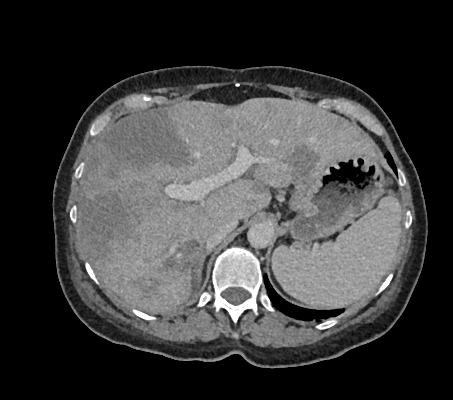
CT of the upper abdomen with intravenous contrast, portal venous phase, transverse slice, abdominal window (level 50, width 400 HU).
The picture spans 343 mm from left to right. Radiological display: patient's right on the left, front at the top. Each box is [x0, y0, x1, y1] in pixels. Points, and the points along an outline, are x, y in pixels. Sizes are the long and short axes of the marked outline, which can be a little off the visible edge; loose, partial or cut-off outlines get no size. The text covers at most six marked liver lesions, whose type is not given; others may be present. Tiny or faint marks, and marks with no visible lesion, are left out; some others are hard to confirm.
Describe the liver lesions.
This slice shows at least six marked areas, which belong to at least four liver lesions. (1a) Hypoattenuating, poorly enhancing part, 80 x 46 mm, in the liver, within [86, 110, 190, 180]. (1b) Large hypoattenuating part, in the right liver lobe, at (108, 220). (1c) 35 x 22 mm oval hypoattenuating part in the liver, within [162, 239, 202, 273]. (2) 29 x 23 mm hypoattenuating, poorly enhancing lesion in the left lobe, within [288, 145, 318, 182]. (3) Hypoattenuating lesion in the right lobe, posteriorly, at (149, 287). (4) Hypoattenuating, poorly enhancing lesion, 11 x 8 mm, in the liver, within [253, 182, 266, 192].
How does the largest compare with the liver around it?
Part 1a is hypoattenuating to the liver parenchyma by about 35 HU (40 versus 75 HU).